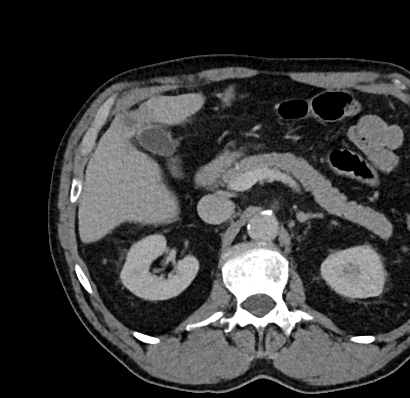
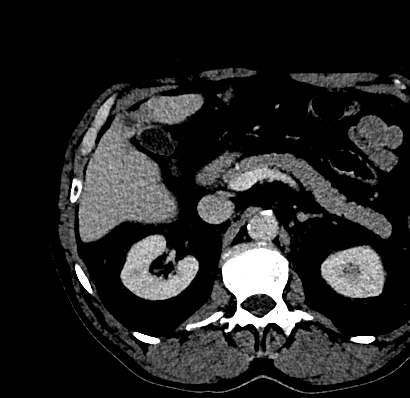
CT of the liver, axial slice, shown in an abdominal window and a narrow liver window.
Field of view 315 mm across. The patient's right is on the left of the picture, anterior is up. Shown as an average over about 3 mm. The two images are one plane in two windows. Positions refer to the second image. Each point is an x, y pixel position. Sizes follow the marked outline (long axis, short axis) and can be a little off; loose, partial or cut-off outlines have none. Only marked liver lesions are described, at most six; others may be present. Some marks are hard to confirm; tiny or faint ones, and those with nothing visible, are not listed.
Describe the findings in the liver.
A hypoattenuating focal lesion is seen in the right hepatic lobe.
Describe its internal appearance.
Its attenuation is about 35 HU; the adjacent liver is about 70 HU.
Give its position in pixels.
It lies at (130, 121).